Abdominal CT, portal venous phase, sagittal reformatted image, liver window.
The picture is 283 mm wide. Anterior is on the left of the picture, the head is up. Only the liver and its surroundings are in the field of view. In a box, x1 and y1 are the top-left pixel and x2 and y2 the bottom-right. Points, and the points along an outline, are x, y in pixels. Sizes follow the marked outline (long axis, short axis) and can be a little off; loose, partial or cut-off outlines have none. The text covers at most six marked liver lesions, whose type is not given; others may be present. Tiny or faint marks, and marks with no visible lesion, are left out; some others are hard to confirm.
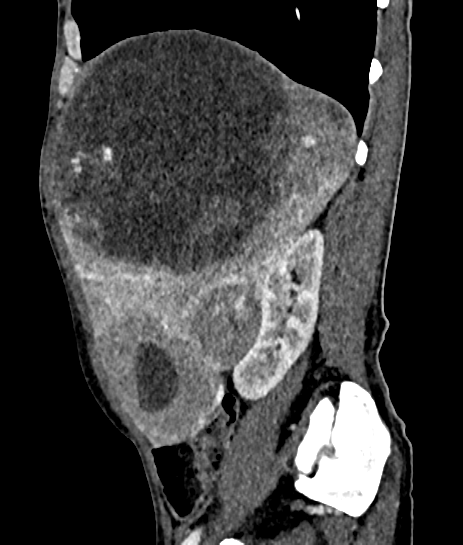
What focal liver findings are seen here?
This plane shows at least four marked areas, which belong to at least three liver lesions. (1a) Large poorly enhancing, hypoattenuating part, in the liver, at (176, 147). (2) Large lobulated hypoattenuating mass in the liver, at (154, 371). (3) 52 by 43 mm hypoattenuating lesion in the right liver lobe, within x1=189 y1=285 x2=261 y2=365. (1b) Hypoattenuating part in the right hepatic lobe, at (304, 184).
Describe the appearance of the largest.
Part 1a is hypoattenuating to the liver parenchyma by about 65 HU (35 versus 100 HU).